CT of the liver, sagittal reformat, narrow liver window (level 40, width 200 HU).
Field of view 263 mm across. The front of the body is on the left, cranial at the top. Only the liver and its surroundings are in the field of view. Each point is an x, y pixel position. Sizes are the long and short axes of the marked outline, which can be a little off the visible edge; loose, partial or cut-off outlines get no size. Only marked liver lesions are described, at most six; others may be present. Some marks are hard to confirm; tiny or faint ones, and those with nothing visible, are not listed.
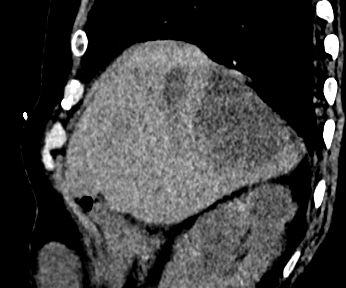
Description: At least two marked liver lesions are seen on this plane. (1) Lesion, 87 x 61 mm, in the right liver lobe, subcapsular, at (240, 130). (2) 39 x 18 mm lesion in the right hepatic lobe, at (174, 90).
Impression: Multiple liver lesions in the right lobe, up to 8.7 cm here.